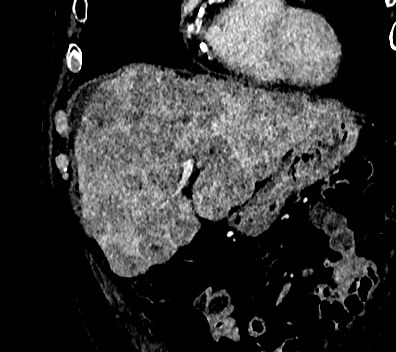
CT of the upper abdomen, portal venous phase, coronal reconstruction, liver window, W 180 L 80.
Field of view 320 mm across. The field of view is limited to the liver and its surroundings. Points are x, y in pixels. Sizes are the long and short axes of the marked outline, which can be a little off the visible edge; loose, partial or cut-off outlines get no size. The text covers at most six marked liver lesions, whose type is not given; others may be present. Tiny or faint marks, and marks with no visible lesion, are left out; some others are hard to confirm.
{"findings": "There are nine marked areas on this plane; they are parts of two liver lesions. (1a) Large hypoattenuating part, in the liver, at (110, 135). (1b) Lobulated hypoattenuating part in the liver, abutting the liver capsule, 7.8 x 4.1 cm overall, at (156, 239). (1c) Large lobulated hypoattenuating part in the left liver lobe, at (225, 186). (1d) 4.0 x 2.8 cm oval hypoattenuating part in the right liver lobe, at (107, 217). (1e) Hypoattenuating part in the left lobe, at (288, 105). (1f) Mildly hypoattenuating part, in the left liver lobe, at (257, 148).", "appearance": "Part 1a measures about 70 HU against about 90 HU in the liver around it. It may consist of adjoining lesions.", "impression": "Multiple liver lesions in both lobes. All are hypoattenuating to the liver."}